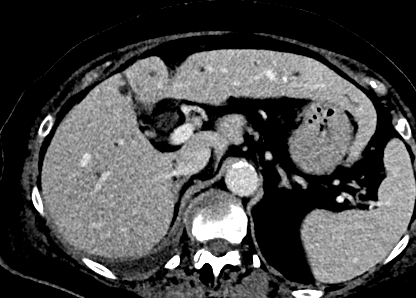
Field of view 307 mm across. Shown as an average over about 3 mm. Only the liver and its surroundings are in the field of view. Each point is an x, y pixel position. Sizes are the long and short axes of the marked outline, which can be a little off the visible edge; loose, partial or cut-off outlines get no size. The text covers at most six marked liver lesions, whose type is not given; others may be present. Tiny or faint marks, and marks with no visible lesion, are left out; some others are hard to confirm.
CT of the upper abdomen with intravenous contrast, portal venous phase, axial slice, narrow liver window (level 70, width 180 HU).
FINDINGS: Hypoattenuating focal lesion in the liver, about 0.8 cm. Location on the image: (124, 90).
Summary: Hypoattenuating focal lesion, 8 mm, in the liver.